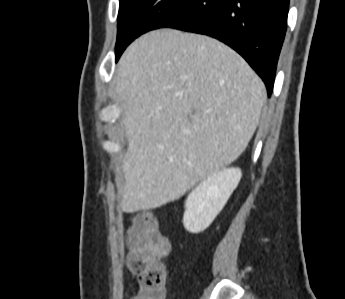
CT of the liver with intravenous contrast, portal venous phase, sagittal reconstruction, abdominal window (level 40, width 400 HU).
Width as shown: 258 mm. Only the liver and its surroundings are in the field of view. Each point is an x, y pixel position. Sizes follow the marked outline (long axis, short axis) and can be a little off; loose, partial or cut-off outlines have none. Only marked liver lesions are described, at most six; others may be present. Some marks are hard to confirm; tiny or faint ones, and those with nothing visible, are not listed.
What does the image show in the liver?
A hypoattenuating lesion is seen in the right liver lobe.
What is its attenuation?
It measures about 70 HU against about 100 HU in the liver around it.
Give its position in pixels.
Position: (192, 115).